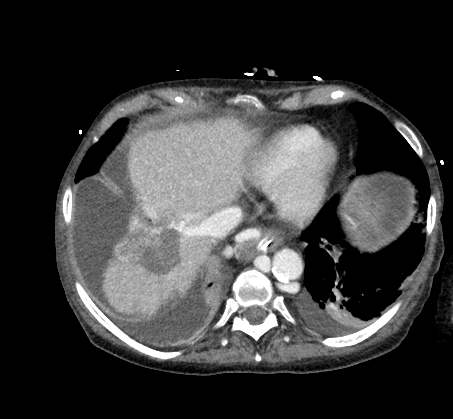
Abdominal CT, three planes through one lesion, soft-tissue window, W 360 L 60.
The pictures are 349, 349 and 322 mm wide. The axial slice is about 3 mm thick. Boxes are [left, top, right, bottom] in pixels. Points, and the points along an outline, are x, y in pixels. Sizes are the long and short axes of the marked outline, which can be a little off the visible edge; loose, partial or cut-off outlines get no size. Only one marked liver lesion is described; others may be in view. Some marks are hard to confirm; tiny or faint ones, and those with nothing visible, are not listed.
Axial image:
This slice shows a hypoattenuating mass in the right lobe, about 51 x 33 mm. It measures about 65 HU against about 115 HU in the liver around it. It is heterogeneous, ranging from about 40 to 100 HU. Its bounding box is [116, 229, 179, 273].
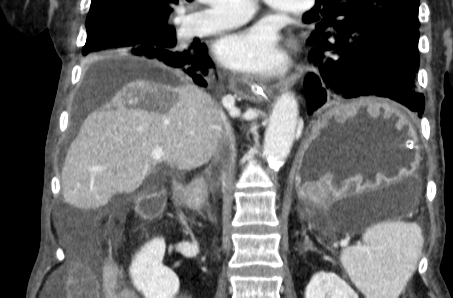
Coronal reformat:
49 x 25 mm. Position: [116, 81, 179, 113].
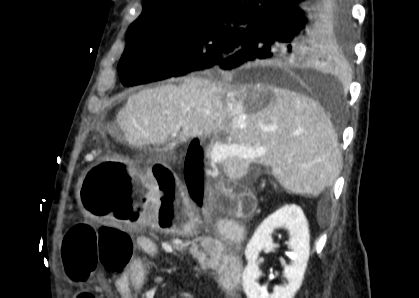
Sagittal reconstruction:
Location on the image: (254, 97).
Impression: Hypoattenuating mass in the right lobe.